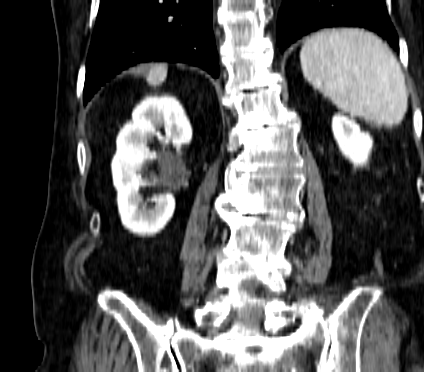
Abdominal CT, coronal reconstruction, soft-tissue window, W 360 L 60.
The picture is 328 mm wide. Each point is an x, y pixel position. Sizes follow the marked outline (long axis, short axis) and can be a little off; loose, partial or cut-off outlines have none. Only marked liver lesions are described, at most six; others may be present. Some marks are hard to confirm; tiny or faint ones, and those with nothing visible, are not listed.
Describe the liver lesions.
There is a focal lesion in the liver, measuring about 17 by 12 mm.